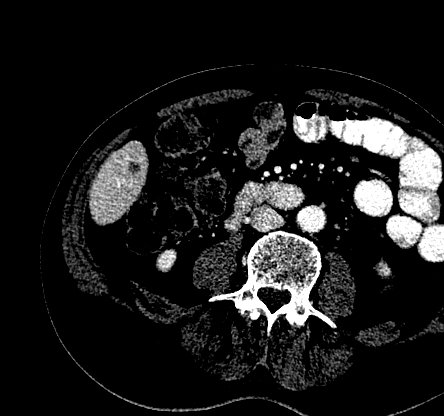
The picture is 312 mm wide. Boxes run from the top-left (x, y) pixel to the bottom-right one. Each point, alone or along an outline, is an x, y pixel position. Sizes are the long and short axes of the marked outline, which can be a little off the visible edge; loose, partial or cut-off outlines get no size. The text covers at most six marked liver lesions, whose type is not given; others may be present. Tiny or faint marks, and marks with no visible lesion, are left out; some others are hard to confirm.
Portal venous liver CT, axial image, liver window, W 160 L 100.
This slice shows a hypoattenuating lesion in the right liver lobe, about 8 mm. It is too small to characterize. Its bounding box is (128, 162) to (139, 172).